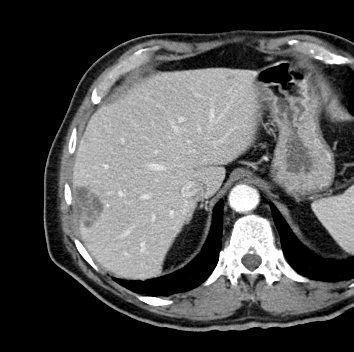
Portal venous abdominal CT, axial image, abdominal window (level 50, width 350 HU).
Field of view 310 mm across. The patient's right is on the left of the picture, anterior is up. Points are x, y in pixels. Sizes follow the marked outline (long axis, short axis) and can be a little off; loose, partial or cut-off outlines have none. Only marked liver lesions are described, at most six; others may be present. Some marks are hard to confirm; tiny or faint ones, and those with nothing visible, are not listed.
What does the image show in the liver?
Oval poorly enhancing, hypoattenuating lesion in the right liver lobe. It is larger on the slices below.
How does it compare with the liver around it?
It measures about 55 HU against about 120 HU in the liver around it. It is well defined.
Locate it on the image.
Location on the image: (88, 206).